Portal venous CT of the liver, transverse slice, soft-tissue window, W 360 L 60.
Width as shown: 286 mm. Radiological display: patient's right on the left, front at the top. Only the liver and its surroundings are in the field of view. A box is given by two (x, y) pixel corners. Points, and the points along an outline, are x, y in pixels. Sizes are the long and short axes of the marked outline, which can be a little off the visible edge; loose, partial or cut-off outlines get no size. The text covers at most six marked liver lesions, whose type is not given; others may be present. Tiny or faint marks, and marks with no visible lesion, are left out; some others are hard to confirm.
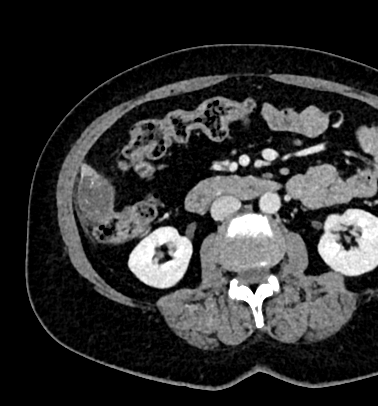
A lesion is seen in the right hepatic lobe; it measures about 34 by 29 mm on this slice. It is partially enhancing, ranging from about 15 to 70 HU. Position: (76, 178)-(112, 221).